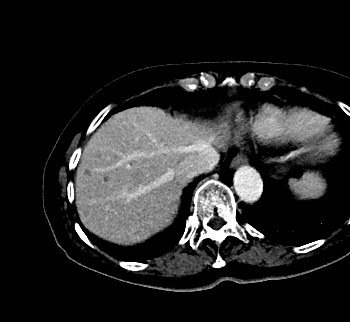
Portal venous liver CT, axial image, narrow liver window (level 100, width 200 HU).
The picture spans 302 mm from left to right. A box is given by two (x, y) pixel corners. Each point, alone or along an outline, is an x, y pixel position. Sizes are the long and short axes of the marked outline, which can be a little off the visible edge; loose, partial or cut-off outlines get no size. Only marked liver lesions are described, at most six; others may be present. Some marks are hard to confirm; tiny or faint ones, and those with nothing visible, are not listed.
FINDINGS: Two focal liver lesions are marked on this slice. (1) Hypoattenuating focal lesion, 5 mm, in the right hepatic lobe, within (85, 170)-(89, 174). (2) 4 mm hypoattenuating focal lesion in the right lobe, outline (104, 177) (106, 177) (107, 180) (104, 180). At this size, both are too small to characterize.
Impression: Multiple liver lesions in the right lobe, up to 5 mm here.